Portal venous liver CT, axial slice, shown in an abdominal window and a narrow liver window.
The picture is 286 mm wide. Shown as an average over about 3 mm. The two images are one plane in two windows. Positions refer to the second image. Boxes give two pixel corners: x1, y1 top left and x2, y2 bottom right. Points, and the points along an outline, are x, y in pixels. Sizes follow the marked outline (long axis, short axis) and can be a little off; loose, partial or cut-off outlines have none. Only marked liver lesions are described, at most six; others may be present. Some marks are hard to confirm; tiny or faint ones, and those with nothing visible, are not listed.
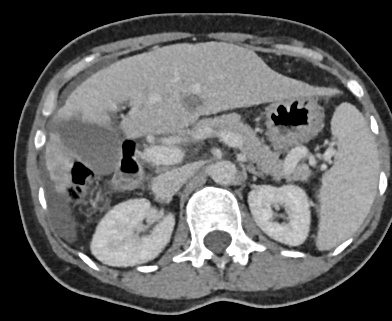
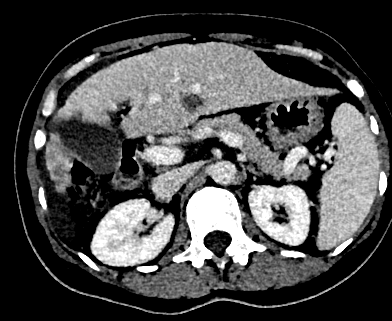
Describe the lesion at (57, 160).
Faintly hypoattenuating lesion in the right hepatic lobe. It is larger on the slices above. It is hypoattenuating to the liver parenchyma by about 10 HU (90 versus 100 HU).
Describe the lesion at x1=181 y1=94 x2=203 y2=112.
Poorly enhancing, hypoattenuating lesion in the liver, about 17 x 14 mm. It measures about 45 HU against about 100 HU in the liver around it. Its margin is well defined.